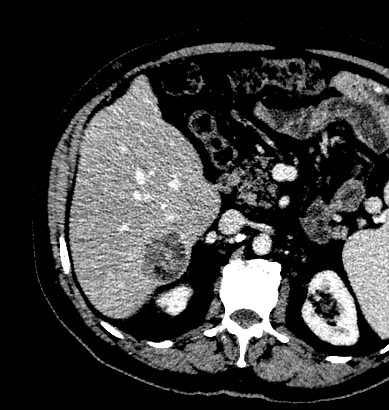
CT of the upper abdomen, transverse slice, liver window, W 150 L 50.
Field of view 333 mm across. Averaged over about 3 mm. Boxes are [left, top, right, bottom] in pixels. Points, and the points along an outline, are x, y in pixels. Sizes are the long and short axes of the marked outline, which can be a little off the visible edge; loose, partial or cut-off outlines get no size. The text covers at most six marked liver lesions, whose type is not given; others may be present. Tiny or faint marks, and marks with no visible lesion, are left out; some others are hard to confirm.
On this image: There is a rounded hypoattenuating mass lesion in the right lobe, abutting the liver capsule, measuring about 4.4 x 3.9 cm. Its attenuation is about 35 HU; the adjacent liver is about 70 HU. Its bounding box is [143, 232, 187, 280].
Conclusion: Rounded hypoattenuating mass lesion in the right lobe, up to 4.4 cm here.